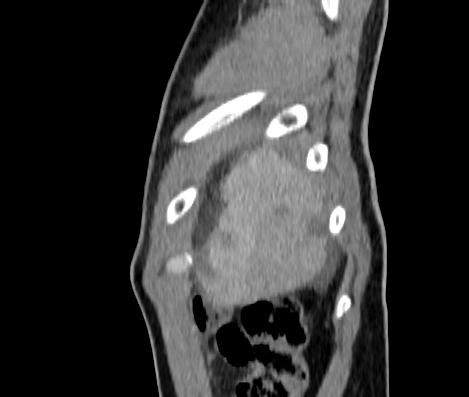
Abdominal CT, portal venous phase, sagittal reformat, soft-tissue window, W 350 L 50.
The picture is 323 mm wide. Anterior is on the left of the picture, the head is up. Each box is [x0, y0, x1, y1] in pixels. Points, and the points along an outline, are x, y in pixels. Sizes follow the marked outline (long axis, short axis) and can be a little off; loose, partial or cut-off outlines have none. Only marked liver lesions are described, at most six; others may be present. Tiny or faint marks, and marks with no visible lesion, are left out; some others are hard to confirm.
On this image: This plane shows four marked areas, which belong to three liver lesions. (1) Hypoattenuating, poorly enhancing focal lesion in the right hepatic lobe, at (315, 225). This plane passes near its edge. (2a) Poorly enhancing, hypoattenuating part in the right lobe, at (204, 265). This plane passes near its edge. (2b) Hypoattenuating, poorly enhancing part in the right lobe, at (227, 240). This plane passes near its edge. (3) 8 mm hypoattenuating lesion in the right liver lobe, within [276, 206, 287, 214]. At this size, lesion 3 is too small to characterize. Lesion 1's attenuation is about 35 HU; the adjacent liver is about 75 HU.
Impression: Multiple liver lesions in the right lobe. All are hypoattenuating to the liver.